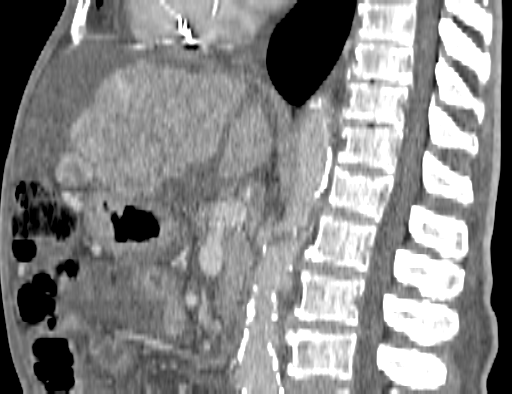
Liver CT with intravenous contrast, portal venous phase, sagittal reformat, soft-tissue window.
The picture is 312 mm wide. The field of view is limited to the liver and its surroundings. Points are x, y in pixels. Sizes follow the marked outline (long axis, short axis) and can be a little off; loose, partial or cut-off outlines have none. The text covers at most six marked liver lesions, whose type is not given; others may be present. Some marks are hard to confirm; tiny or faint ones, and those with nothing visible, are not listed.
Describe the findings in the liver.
There is a large lesion in the left hepatic lobe.
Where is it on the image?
Position: (132, 125).